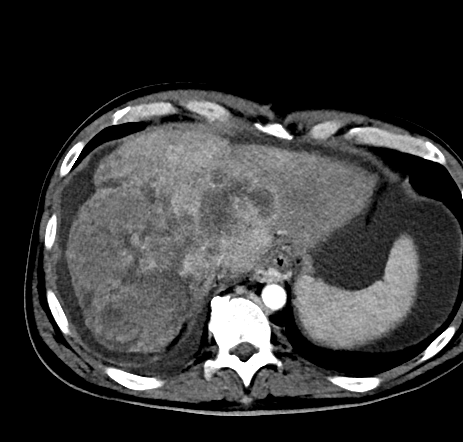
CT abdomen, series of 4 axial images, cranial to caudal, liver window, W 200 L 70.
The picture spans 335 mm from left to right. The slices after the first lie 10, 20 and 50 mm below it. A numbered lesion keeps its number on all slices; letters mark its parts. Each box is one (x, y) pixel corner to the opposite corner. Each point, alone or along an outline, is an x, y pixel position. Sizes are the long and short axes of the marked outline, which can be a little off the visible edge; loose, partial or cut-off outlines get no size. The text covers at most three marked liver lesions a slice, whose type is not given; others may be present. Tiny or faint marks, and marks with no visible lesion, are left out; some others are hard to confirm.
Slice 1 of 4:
(1) Large slightly hypoattenuating lesion in the liver. It is hypoattenuating to the liver parenchyma by about 15 HU (55 versus 70 HU). It may consist of adjoining lesions. It lies at (228, 206).
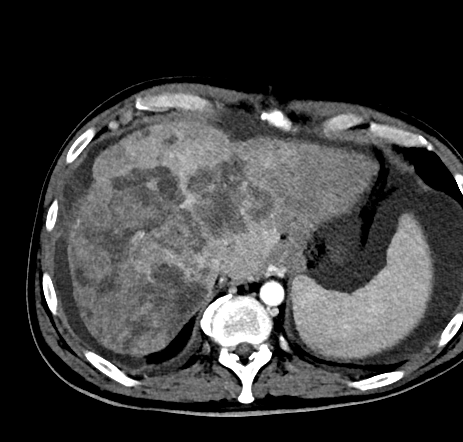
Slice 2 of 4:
Three marked liver lesions are seen on this slice. (1) Large hypoattenuating lesion, in the liver, at (227, 201). (2) Oval hypoattenuating lesion, 10 x 7 mm, in the liver, within (164, 135) to (176, 145). (3) 6 mm hypoattenuating lesion in the liver, within (142, 129) to (148, 135). At this size, lesion 3 is too small to characterize. Lesion 1 is hypoattenuating to the liver parenchyma by about 25 HU (50 versus 75 HU). It could be a cluster of lesions or two adjacent lesions that have merged.
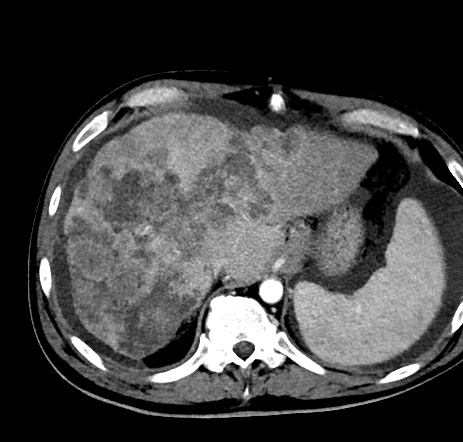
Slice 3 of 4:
This slice shows three marked areas, which belong to two liver lesions. (1a) Large hypoattenuating part, in the liver, at (115, 300). (1b) Slightly hypoattenuating part in the left lobe, at (287, 143). (4) 10 x 8 mm rounded hypoattenuating focal lesion in the right hepatic lobe, within (78, 184) to (88, 196). Part 1a is hypoattenuating to the liver parenchyma by about 30 HU (55 versus 85 HU). It could be a cluster of lesions or two adjacent lesions that have merged.
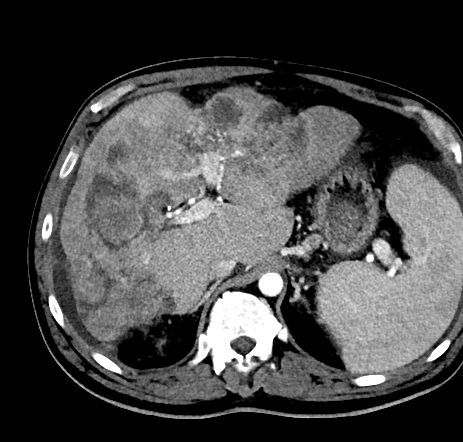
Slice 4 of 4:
This slice shows five marked areas, which belong to two liver lesions. (1a) Large hypoattenuating part, in the right liver lobe, at (102, 295). (1b) Large hypoattenuating part, mainly in the right lobe, at (115, 211). (1c) Hypoattenuating part, in the left hepatic lobe, at (279, 139). Part 1a's attenuation is about 60 HU; the adjacent liver is about 80 HU.
Impression: Five marked liver lesions are seen on these slices in both lobes.